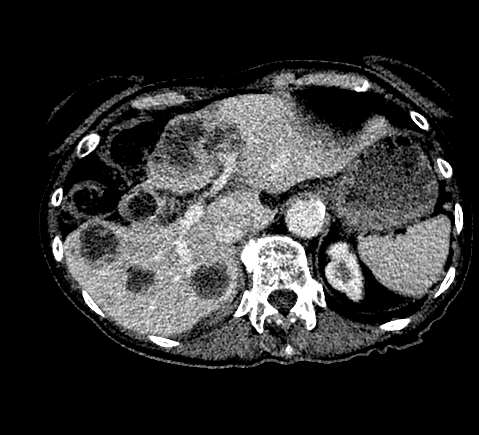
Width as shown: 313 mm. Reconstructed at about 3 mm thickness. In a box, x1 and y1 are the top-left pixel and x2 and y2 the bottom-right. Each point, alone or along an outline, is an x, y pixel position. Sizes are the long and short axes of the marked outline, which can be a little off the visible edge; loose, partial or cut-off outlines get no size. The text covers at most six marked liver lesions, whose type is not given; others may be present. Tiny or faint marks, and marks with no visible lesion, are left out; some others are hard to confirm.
CT of the liver, portal venous phase, axial image, liver window.
- Findings: At least four marked liver lesions are seen on this slice. (1) Oval hypoattenuating mass, 6.1 x 3.8 cm, in the liver, outline 184,118 211,119 214,123 234,124 237,127 244,144 238,151 227,159 207,164 197,174 182,178 164,172 159,169 154,162 154,155 158,143 165,128 171,122. (2) Poorly enhancing, hypoattenuating focal lesion, 2.9 x 2.6 cm, in the right lobe, outline 92,224 100,224 109,229 116,236 118,240 117,253 112,261 95,264 89,262 81,255 81,232 83,229. (3) Rounded hypoattenuating, poorly enhancing lesion, 2.6 x 2.5 cm, mainly in the right lobe, outline 216,262 221,263 226,267 229,275 229,284 226,291 222,295 216,298 204,298 193,288 191,284 191,276 198,267. (4) Rounded hypoattenuating lesion, 2.0 x 1.8 cm, in the right lobe, posteriorly, outline 131,266 137,266 142,269 149,270 154,274 153,282 146,289 139,292 132,292 126,287 127,269.
- Appearance: Lesion 1's attenuation is about 55 HU; the adjacent liver is about 100 HU. It is partially enhancing, ranging from about 25 to 95 HU.
- Impression: Multiple liver lesions, up to 6.1 cm here. All are hypoattenuating to the liver.